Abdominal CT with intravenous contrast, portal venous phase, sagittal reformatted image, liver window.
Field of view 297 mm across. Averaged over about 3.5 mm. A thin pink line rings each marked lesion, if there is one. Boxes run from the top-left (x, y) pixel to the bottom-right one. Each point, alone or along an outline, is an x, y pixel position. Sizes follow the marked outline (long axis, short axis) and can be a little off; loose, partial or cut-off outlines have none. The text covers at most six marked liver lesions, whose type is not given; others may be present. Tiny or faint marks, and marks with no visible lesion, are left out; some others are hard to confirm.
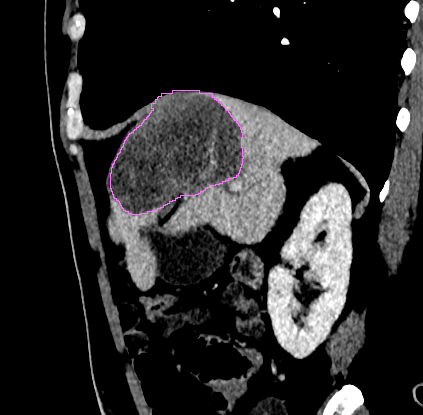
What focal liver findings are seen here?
An oval hypoattenuating, poorly enhancing mass lesion is seen mainly in the right lobe, subcapsular; it measures about 101 by 76 mm on this plane.
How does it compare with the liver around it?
Its attenuation is about 45 HU; the adjacent liver is about 95 HU.